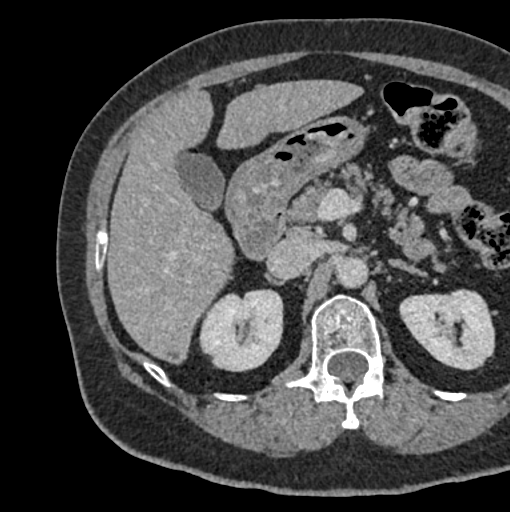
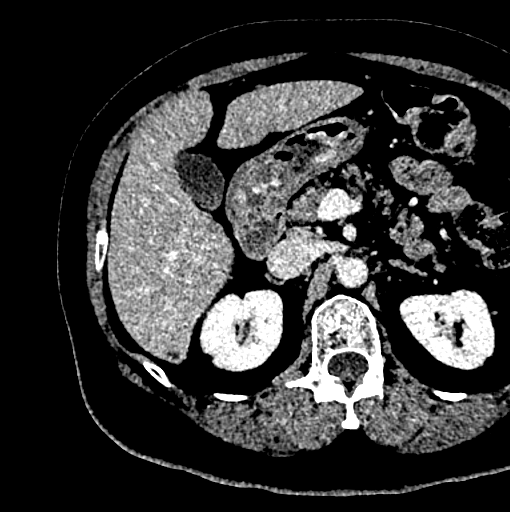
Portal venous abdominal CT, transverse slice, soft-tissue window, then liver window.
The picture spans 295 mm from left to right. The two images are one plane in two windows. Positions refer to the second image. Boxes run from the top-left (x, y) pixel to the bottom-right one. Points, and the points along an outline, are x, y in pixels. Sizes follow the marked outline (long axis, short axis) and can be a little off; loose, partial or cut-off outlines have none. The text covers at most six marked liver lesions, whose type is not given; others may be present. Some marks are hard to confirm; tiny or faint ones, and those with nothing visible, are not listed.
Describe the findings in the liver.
A hypoattenuating lesion is seen in the right lobe, abutting the liver capsule; it measures about 7 x 5 mm on this slice.
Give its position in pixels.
Location on the image: (168, 351) to (179, 359).